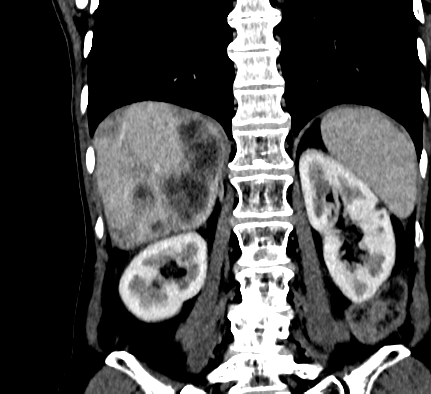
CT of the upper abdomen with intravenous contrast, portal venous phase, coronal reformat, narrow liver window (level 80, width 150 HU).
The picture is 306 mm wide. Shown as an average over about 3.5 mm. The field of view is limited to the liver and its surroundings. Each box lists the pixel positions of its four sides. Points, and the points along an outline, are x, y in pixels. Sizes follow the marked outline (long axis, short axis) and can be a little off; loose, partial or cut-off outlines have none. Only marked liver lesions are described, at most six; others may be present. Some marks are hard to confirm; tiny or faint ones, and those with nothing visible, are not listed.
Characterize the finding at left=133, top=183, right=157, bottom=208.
Rounded hypoattenuating, poorly enhancing focal lesion in the right lobe, about 19 x 18 mm. It measures about 60 HU against about 95 HU in the liver around it.
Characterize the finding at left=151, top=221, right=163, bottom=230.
Hypoattenuating focal lesion in the right lobe, about 9 x 7 mm.
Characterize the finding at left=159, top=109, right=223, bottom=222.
Lobulated poorly enhancing, hypoattenuating mass mainly in the right lobe, about 81 x 40 mm overall. It measures about 50 HU against about 90 HU in the liver around it. Its outline is notched, as when neighboring lesions touch.